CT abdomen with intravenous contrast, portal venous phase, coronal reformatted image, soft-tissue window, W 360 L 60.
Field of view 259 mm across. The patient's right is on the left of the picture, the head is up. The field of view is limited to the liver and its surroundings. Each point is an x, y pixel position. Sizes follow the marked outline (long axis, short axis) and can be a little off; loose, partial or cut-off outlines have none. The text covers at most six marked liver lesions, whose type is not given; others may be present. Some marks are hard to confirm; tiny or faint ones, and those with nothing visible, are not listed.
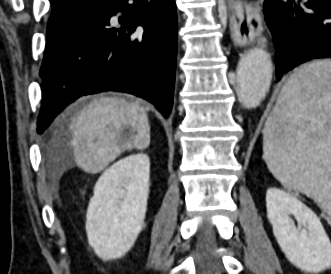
Round hypoattenuating, poorly enhancing lesion in the right hepatic lobe, about 21 x 18 mm. Its attenuation is about 50 HU; the adjacent liver is about 95 HU.